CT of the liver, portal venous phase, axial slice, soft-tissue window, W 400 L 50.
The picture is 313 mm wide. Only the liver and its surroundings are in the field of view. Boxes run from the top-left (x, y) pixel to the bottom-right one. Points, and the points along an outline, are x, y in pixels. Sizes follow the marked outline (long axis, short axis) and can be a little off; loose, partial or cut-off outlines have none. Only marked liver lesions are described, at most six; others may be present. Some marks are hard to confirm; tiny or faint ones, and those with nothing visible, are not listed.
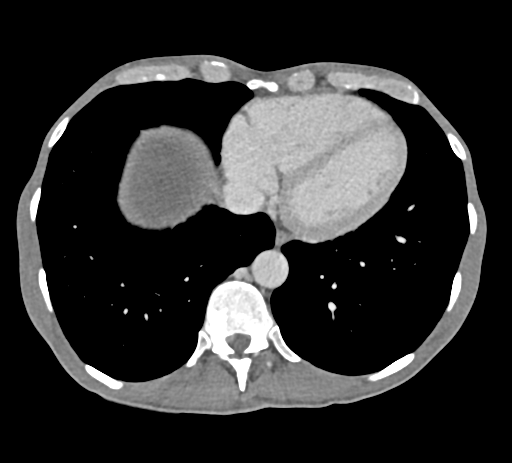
Description: There is a large hypoattenuating lesion in the liver. It is larger on the slices below. It is hypoattenuating to the liver parenchyma by about 95 HU (40 versus 135 HU). Its attenuation is heterogeneous, from about -20 to 70 HU. Location on the image: (167, 175).
Impression: Large hypoattenuating lesion in the liver on this slice.